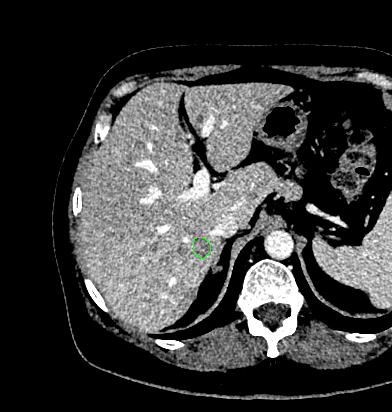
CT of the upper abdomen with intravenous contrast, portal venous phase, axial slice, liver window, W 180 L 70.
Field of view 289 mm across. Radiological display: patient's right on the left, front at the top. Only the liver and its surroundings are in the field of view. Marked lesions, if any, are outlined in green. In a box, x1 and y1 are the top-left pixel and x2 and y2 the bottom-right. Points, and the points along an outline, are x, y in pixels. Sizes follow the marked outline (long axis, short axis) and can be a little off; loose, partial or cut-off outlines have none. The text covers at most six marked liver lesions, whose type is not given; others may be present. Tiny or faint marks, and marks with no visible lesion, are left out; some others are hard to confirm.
FINDINGS: Faintly hypoattenuating focal lesion in the right hepatic lobe, about 1.5 x 1.2 cm. It is hypoattenuating to the liver parenchyma by about 15 HU (75 versus 90 HU).
Impression: Faintly hypoattenuating focal lesion in the right hepatic lobe, up to 1.5 cm here.